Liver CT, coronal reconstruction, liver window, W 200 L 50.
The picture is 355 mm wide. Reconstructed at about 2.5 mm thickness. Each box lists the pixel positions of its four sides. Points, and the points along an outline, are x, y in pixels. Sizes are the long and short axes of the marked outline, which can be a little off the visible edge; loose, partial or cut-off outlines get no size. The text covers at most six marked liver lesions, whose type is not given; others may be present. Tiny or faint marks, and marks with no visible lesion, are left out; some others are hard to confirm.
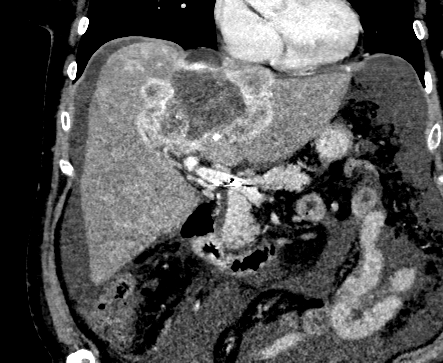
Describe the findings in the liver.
There is a large lobulated heterogeneous lesion in the liver.
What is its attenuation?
Its attenuation is heterogeneous, from about 15 to 105 HU. It could be a cluster of lesions or two adjacent lesions that have merged.
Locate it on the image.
Location on the image: (205, 101).